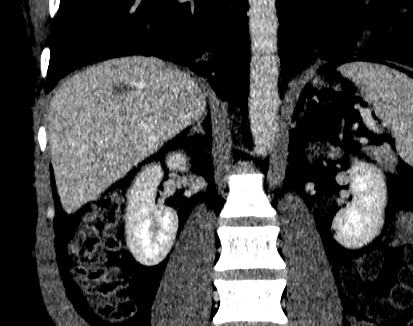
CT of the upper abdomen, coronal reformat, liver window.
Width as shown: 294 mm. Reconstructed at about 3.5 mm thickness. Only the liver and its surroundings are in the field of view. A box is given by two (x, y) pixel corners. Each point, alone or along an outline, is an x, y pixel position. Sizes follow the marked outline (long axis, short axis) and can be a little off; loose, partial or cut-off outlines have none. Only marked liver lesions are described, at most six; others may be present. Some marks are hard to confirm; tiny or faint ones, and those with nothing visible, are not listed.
- Findings: An ovoid hypoattenuating lesion is seen in the right lobe; it measures about 14 by 9 mm on this plane.
- Appearance: Its attenuation is about 65 HU; the adjacent liver is about 100 HU.
- Position: Its bounding box is (112, 83)-(131, 95).
- Impression: Ovoid hypoattenuating lesion in the right lobe, 1.4 cm on this plane.